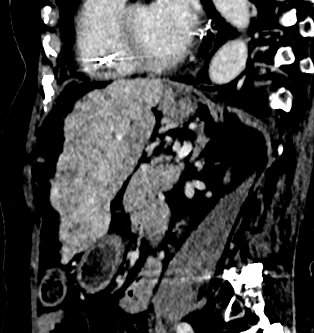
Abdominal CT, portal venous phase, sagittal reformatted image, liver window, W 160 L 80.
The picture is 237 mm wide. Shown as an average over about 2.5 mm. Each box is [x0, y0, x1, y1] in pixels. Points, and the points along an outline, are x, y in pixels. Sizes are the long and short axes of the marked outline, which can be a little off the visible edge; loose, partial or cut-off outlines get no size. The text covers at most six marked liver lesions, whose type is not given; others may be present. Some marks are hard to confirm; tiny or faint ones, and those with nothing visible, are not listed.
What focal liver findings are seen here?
Hypoattenuating lesion in the left lobe.
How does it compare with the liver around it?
It is hypoattenuating to the liver parenchyma by about 30 HU (60 versus 90 HU).
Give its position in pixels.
Location on the image: (68, 171).